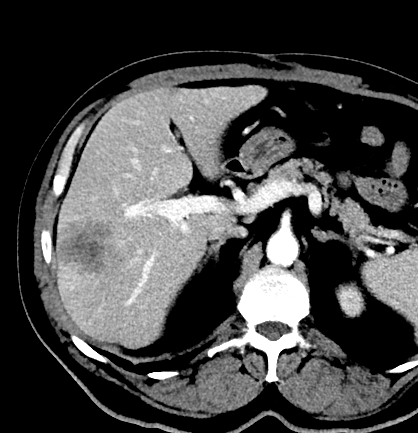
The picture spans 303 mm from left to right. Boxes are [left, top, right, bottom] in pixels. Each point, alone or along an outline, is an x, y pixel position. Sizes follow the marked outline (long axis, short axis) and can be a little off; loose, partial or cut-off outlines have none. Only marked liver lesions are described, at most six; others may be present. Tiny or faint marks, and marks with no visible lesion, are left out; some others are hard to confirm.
CT of the liver, axial image, liver window, W 180 L 60.
Description: There is a rounded hypoattenuating lesion in the right liver lobe, measuring about 4.3 x 4.1 cm. Its attenuation is about 65 HU; the adjacent liver is about 90 HU. Its edge follows 79,221 103,223 107,225 111,231 109,241 111,245 112,255 108,265 101,272 95,273 81,271 72,263 68,263 62,260 59,255 59,245 62,236 62,230 69,223.
IMPRESSION: Rounded hypoattenuating lesion in the right liver lobe, up to 4.3 cm here.